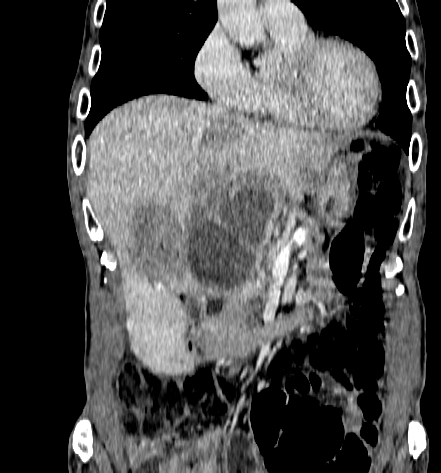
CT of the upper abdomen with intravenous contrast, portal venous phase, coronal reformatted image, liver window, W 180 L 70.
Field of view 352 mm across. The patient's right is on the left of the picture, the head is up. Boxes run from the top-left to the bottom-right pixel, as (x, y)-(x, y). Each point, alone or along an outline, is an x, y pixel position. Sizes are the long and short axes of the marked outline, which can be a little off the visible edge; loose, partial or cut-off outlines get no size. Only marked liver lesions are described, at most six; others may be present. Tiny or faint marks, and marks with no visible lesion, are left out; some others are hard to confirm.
On this image: This plane shows at least two marked areas that join into one lesion outside it. (1a) Large lobulated hypoattenuating, poorly enhancing part in the liver, at (230, 212). (1b) 36 x 25 mm hypoattenuating part mainly in the left lobe, within (201, 113)-(244, 147). Part 1a is hypoattenuating to the liver parenchyma by about 35 HU (55 versus 90 HU). It may consist of adjoining lesions.